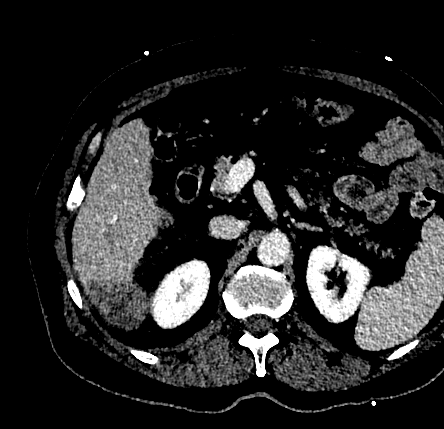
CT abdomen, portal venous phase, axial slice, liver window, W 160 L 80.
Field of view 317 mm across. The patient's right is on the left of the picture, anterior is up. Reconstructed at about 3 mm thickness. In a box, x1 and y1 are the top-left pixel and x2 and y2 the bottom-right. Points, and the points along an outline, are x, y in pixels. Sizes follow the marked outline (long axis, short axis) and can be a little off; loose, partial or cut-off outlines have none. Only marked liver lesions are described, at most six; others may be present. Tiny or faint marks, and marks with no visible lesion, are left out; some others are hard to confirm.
A hypoattenuating, poorly enhancing lesion is seen in the right lobe, toward the back. It is hypoattenuating to the liver parenchyma by about 40 HU (45 versus 85 HU). Position: (120, 303).